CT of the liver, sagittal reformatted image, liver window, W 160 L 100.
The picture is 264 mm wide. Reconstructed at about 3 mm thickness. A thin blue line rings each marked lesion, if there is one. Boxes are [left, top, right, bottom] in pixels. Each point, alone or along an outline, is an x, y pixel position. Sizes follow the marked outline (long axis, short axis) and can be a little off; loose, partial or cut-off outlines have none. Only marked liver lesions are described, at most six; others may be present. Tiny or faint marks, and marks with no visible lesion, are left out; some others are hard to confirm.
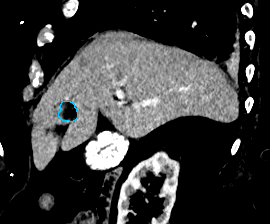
This plane shows a rounded hypoattenuating focal lesion mainly in the right lobe, about 20 x 17 mm.